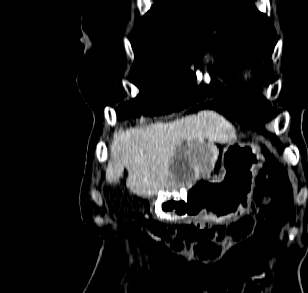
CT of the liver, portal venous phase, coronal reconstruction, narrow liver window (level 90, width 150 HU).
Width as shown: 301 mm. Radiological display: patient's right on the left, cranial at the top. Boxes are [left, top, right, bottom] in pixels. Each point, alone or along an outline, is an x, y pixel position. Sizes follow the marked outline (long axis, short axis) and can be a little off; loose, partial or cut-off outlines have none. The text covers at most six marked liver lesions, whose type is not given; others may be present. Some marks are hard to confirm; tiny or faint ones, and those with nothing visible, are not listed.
{"findings": "Hypoattenuating mass in the left lobe.", "appearance": "It measures about 85 HU against about 115 HU in the liver around it.", "position": "It lies at (195, 153).", "impression": "Hypoattenuating mass in the left lobe."}